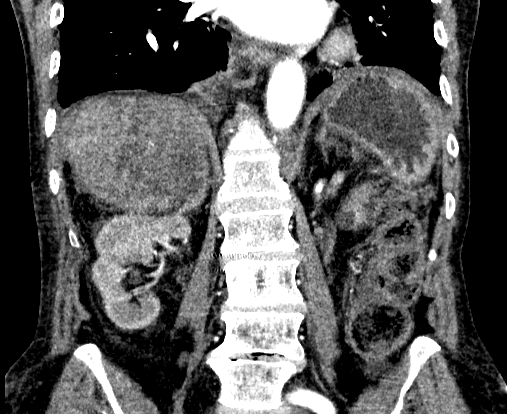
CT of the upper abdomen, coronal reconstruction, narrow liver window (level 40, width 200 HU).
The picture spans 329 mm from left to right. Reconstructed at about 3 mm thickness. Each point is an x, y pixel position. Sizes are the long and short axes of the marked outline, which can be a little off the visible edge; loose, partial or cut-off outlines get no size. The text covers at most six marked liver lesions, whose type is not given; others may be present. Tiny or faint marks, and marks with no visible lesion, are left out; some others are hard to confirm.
Findings: A round lesion is seen mainly in the right lobe; it measures about 62 x 53 mm on this plane.
Impression: Round lesion, 6.2 cm, mainly in the right lobe.